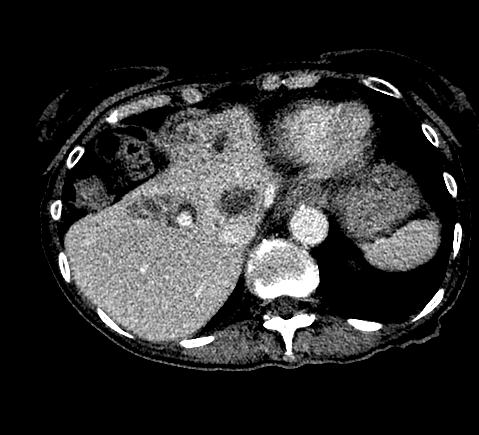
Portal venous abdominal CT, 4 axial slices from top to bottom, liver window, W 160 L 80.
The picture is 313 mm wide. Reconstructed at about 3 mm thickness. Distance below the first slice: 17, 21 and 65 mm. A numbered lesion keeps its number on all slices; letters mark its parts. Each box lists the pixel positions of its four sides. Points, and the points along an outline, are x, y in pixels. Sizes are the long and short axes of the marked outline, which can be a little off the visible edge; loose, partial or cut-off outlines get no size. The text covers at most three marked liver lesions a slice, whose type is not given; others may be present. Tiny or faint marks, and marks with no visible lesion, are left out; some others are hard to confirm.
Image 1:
This slice shows two marked liver lesions. (1) Heterogeneously enhancing mass lesion in the liver, at (196, 140). (2) Ovoid hypoattenuating, poorly enhancing focal lesion, 28 x 20 mm, in the liver, within left=219, top=186, right=260, bottom=217. Lesion 1 is partially enhancing, ranging from about 35 to 105 HU.
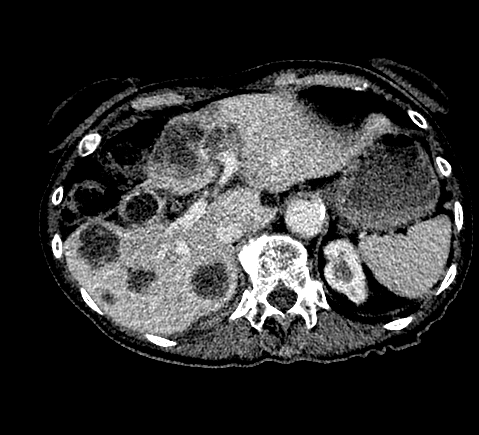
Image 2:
Six marked liver lesions are seen on this slice. (1) Large hypoattenuating mass in the liver, at (186, 147). (3) Round hypoattenuating mass, 30 x 27 mm, in the right lobe, within left=78, top=224, right=119, bottom=267. (4) Round hypoattenuating focal lesion, 27 x 26 mm, mainly in the right lobe, within left=191, top=262, right=229, bottom=298. Lesion 1's attenuation is about 55 HU; the adjacent liver is about 100 HU. It enhances only in part, measuring from about 25 to 100 HU.
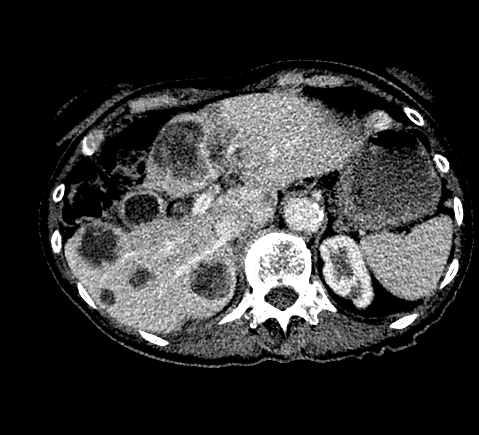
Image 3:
This slice shows five marked liver lesions. (1) Hypoattenuating mass, 58 x 42 mm, in the liver, within left=152, top=120, right=236, bottom=181. (3) Rounded hypoattenuating focal lesion, 29 x 27 mm, in the right hepatic lobe, within left=78, top=225, right=118, bottom=267. (4) 28 x 26 mm hypoattenuating, poorly enhancing lesion mostly in the right hepatic lobe, within left=190, top=261, right=230, bottom=298. Lesion 1 is hypoattenuating to the liver parenchyma by about 45 HU (50 versus 95 HU). It enhances only in part, measuring from about 25 to 95 HU.
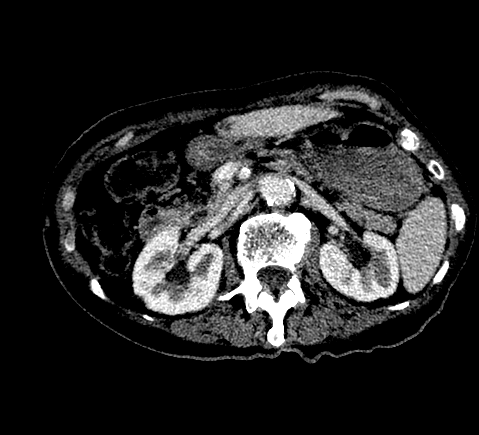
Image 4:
(5) This slice shows a hypoattenuating focal lesion in the liver, subcapsular, about 8 mm. It lies within left=218, top=121, right=230, bottom=130.
Impression: These slices show eight marked liver lesions.